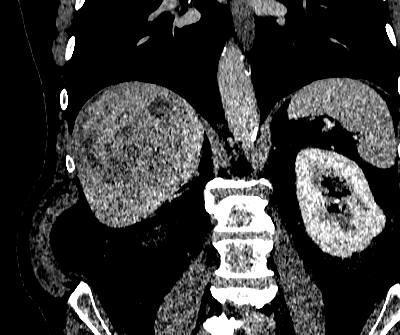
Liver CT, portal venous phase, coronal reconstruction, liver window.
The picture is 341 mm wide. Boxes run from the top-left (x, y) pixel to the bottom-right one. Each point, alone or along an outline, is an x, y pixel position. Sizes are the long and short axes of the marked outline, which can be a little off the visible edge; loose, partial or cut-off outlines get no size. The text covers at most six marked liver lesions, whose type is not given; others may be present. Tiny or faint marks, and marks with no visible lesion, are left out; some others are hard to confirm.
There is a large lesion with heterogeneous enhancement in the right lobe. Its values run from about 40 to 110 HU. It lies at (135, 142).